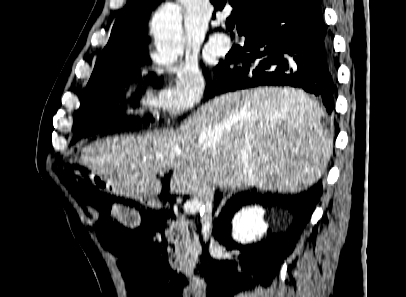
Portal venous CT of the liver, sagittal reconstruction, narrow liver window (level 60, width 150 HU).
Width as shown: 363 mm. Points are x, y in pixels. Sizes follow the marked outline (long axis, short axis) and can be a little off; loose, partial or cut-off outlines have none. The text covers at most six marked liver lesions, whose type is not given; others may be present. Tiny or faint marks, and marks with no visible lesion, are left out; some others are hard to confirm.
This plane shows a faintly hypoattenuating mass in the right lobe, abutting the liver capsule, about 7.2 x 6.4 cm. It measures about 85 HU against about 95 HU in the liver around it. Location on the image: (286, 159).